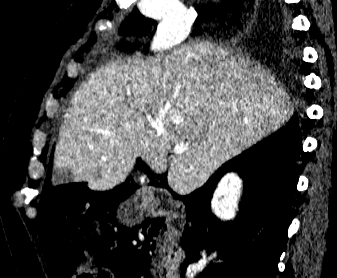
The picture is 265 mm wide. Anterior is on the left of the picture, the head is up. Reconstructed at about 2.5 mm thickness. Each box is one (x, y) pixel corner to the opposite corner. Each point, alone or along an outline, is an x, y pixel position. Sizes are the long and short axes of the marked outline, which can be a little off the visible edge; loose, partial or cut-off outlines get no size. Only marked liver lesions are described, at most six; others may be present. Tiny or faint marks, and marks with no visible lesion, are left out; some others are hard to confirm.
CT abdomen, portal venous phase, sagittal reconstruction, liver window, W 180 L 100.
{"findings": "This plane shows a round hypoattenuating lesion in the liver, about 1.8 x 1.6 cm.", "appearance": "Its attenuation is about 75 HU; the adjacent liver is about 125 HU.", "position": "58,167 65,167 70,169 73,176 73,180 69,182 62,182 61,184 55,184 52,180 52,176 54,168.", "impression": "Round hypoattenuating lesion in the liver, 1.8 cm on this plane."}